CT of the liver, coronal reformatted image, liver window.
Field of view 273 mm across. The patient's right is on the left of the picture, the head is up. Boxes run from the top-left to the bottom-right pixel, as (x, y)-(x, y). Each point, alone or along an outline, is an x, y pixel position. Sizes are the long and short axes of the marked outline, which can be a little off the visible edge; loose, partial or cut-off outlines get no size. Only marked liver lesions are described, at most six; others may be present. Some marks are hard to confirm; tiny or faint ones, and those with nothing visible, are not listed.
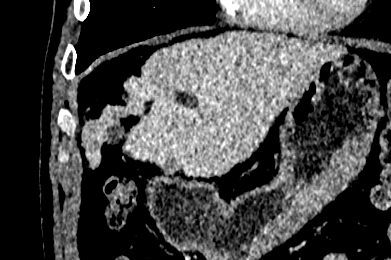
On this image: Two marked liver lesions are seen on this plane. (1) Oval hypoattenuating lesion, 1.7 x 1.2 cm, in the liver, outline (179, 92) (192, 93) (197, 100) (197, 105) (194, 108) (185, 108) (184, 106) (180, 105) (175, 99) (176, 94). (2) 1.3 x 1.2 cm rounded hypoattenuating lesion in the right liver lobe, subcapsular, outline (112, 124) (117, 124) (121, 127) (122, 136) (118, 141) (111, 141) (107, 136) (106, 130). Lesion 1 measures about 30 HU against about 100 HU in the liver around it. It is well defined.
IMPRESSION: Two liver lesions, the largest 1.7 cm on this plane.